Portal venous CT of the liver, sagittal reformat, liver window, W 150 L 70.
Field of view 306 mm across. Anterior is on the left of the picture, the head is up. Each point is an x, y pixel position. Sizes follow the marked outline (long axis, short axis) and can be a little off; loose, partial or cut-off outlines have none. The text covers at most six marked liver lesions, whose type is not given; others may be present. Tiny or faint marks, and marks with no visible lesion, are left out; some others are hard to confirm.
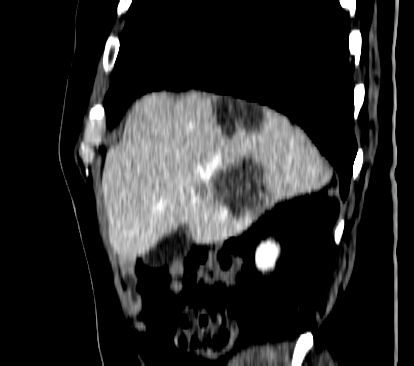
- Findings: Two focal liver lesions are marked on this plane. (1) Hypoattenuating mass lesion in the right liver lobe, at (240, 188). (2) 4.1 x 3.1 cm hypoattenuating mass lesion in the right hepatic lobe, abutting the liver capsule, at (231, 115).
- Appearance: Lesion 1 is hypoattenuating to the liver parenchyma by about 55 HU (40 versus 95 HU). It is partially enhancing, ranging from about 25 to 75 HU.
- Impression: Multiple liver lesions in the right lobe.